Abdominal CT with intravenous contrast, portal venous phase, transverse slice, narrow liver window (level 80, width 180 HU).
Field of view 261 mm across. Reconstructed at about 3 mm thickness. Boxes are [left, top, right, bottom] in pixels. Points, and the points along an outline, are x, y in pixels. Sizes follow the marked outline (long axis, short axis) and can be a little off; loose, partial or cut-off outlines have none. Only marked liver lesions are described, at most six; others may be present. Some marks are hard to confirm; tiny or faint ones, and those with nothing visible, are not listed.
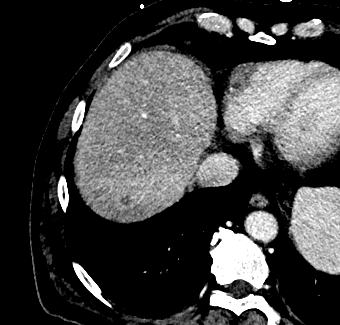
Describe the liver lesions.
Hypoattenuating lesion in the right liver lobe, about 7 mm.
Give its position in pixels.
Its edge follows 124,196 128,196 128,204 124,204 121,201 122,197.